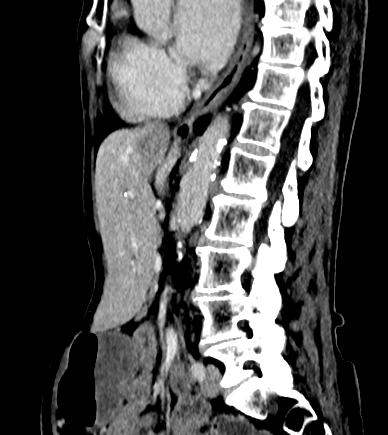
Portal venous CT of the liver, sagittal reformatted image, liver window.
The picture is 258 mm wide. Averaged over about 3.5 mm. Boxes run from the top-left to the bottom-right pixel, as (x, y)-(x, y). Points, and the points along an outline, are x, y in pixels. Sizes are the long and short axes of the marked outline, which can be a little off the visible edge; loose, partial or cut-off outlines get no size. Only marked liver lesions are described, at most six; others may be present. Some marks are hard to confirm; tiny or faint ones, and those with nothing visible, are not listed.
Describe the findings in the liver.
There is a rounded faintly hypoattenuating lesion in the liver, measuring about 21 x 17 mm.
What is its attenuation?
Its attenuation is about 80 HU; the adjacent liver is about 90 HU.
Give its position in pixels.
Its bounding box is (139, 132)-(166, 158).